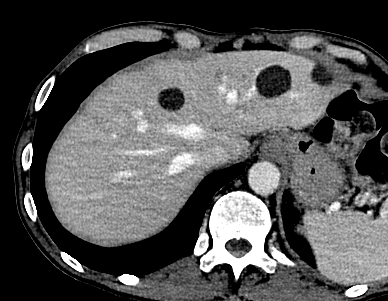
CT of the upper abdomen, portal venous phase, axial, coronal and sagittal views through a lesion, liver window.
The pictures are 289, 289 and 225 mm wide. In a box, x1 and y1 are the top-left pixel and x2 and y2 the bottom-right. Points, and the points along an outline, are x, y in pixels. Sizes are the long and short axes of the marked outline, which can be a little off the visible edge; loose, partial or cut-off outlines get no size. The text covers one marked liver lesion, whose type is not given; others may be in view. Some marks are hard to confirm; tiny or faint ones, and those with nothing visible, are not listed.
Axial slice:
A rounded hypoattenuating lesion is seen in the left lobe; it measures about 27 x 22 mm on this slice. It is hypoattenuating to the liver parenchyma by about 105 HU (10 versus 115 HU). It is well circumscribed. Its outline runs through 273,66 279,66 288,72 289,86 282,93 267,97 259,92 257,87 257,78 262,71.
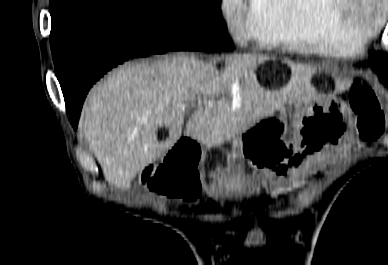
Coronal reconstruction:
26 x 23 mm. Its outline runs through 265,60 283,60 283,63 286,64 287,67 289,67 289,79 287,80 285,86 280,86 279,89 266,89 265,86 261,86 259,80 257,79 257,67 259,67 260,64 264,64.
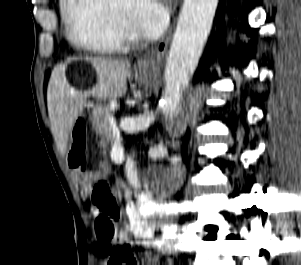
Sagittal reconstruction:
26 x 22 mm. Its outline runs through 71,60 89,60 89,63 92,67 94,67 96,74 95,86 90,86 89,89 76,89 75,86 70,86 69,80 66,76 66,70 71,63.
Summary: The lesion is 2.5 x 2.4 x 2.2 cm in extent (transverse x anteroposterior x craniocaudal), about 7.3 mL.